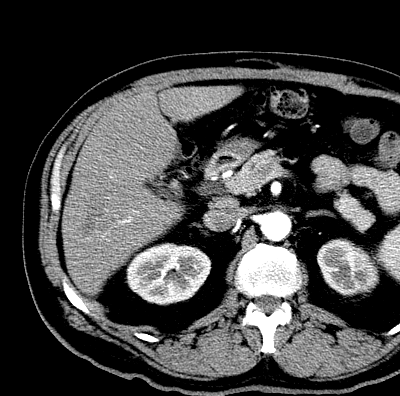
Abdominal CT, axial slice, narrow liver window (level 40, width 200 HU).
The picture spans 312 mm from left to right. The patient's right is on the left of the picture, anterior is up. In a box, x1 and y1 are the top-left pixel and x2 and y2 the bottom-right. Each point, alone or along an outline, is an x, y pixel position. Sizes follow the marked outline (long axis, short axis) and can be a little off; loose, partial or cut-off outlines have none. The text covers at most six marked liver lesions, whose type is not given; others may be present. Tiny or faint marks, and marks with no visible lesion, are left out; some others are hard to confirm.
A mildly hypoattenuating lesion is seen in the right liver lobe. This slice passes near its lower end. It measures about 50 HU against about 60 HU in the liver around it. It lies at (95, 221).